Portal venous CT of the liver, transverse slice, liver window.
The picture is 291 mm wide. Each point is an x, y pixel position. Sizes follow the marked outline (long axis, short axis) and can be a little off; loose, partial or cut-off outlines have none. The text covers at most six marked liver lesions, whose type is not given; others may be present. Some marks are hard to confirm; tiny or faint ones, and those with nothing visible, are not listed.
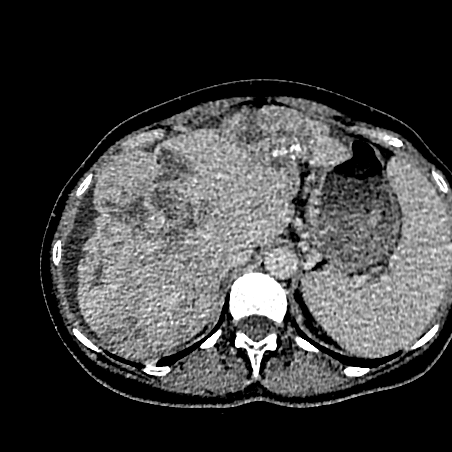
{"findings": "This slice shows three marked areas, which belong to two liver lesions. (1a) Large hypoattenuating part mainly in the right lobe, at (164, 212). (2) Lobulated hypoattenuating lesion in the left hepatic lobe, at (254, 133). (1b) Hypoattenuating part, 12 by 7 mm, in the right lobe, at (97, 280).", "appearance": "Part 1a's attenuation is about 60 HU; the adjacent liver is about 90 HU. It enhances only in part, measuring from about 30 to 100 HU. It could be a cluster of lesions or two adjacent lesions that have merged.", "impression": "Multiple liver lesions in both lobes. All are hypoattenuating to the liver."}